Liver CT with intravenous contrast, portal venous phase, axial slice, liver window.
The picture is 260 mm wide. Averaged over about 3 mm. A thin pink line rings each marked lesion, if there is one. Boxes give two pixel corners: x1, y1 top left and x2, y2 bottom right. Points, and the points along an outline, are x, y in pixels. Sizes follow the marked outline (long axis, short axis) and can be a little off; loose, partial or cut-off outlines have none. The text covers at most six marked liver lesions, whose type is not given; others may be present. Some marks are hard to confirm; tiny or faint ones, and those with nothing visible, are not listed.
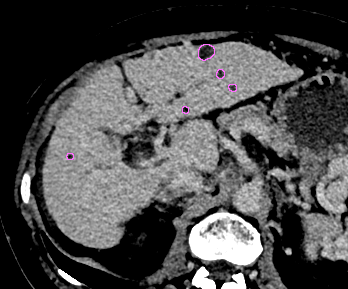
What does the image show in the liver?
Five marked liver lesions are seen on this slice. (1) 1.2 x 1.0 cm round hypoattenuating lesion in the left lobe, subcapsular, at (206, 51). (2) Hypoattenuating lesion, 0.6 cm, in the left hepatic lobe, at (220, 74). (3) 0.6 cm hypoattenuating lesion in the left lobe, at (232, 87). (4) Hypoattenuating focal lesion, 0.4 cm, in the liver, at (185, 109). (5) Hypoattenuating lesion, 0.4 cm, in the right lobe, at (70, 156). At this size, lesions 2, 3, 4 and 5 are too small to characterize.
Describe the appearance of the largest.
Lesion 1 measures about 20 HU against about 95 HU in the liver around it. It is well defined.